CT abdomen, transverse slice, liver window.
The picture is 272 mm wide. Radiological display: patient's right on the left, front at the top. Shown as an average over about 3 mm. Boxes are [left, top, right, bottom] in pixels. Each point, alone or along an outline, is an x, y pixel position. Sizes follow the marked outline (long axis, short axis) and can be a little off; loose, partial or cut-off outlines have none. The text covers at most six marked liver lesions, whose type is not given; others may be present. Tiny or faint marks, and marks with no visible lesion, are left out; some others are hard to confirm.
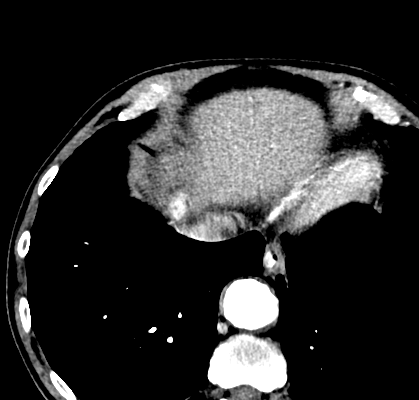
On this image: This slice shows a hyperattenuating lesion in the liver, about 15 x 13 mm. It measures about 105 HU against about 45 HU in the liver around it. Its outline runs through 177,198 182,198 184,200 185,211 182,218 174,219 167,213 167,204.
IMPRESSION: Hyperattenuating lesion, 1.5 cm, in the liver.